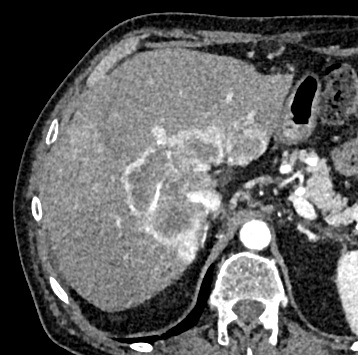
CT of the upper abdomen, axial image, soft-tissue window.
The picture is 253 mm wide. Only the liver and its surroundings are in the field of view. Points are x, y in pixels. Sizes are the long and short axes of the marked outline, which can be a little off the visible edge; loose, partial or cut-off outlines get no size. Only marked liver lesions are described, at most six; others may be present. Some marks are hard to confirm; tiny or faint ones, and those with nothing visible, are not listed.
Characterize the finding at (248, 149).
Lesion in the left liver lobe, subcapsular.
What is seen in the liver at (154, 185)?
Large lesion mainly in the right lobe. It is heterogeneous, ranging from about 40 to 140 HU. It could be a cluster of lesions or two adjacent lesions that have merged.
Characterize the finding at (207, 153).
Lesion in the liver.